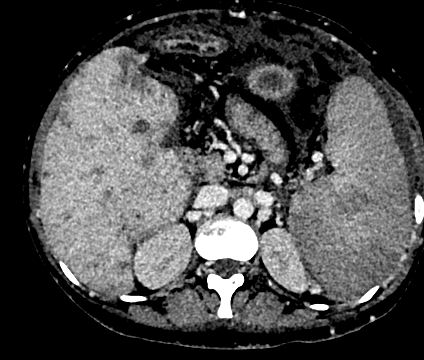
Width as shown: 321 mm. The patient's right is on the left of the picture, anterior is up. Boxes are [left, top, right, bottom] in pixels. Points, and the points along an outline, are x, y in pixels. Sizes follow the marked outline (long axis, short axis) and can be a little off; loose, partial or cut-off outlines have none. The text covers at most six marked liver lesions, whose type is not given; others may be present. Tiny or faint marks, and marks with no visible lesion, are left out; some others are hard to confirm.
Portal venous abdominal CT, axial slice, liver window.
FINDINGS: There are at least 11 marked areas on this slice; they are parts of at least ten liver lesions. (1a) Poorly enhancing, hypoattenuating part in the liver, at (130, 76). It is larger on the slices above. (2) 1.5 x 1.2 cm hypoattenuating focal lesion in the liver, within [132, 119, 151, 134]. (3) Hypoattenuating lesion in the right liver lobe, anteriorly, at (63, 117). This slice passes near its upper end. (4) Hypoattenuating focal lesion, 0.9 cm, in the liver, within [143, 154, 153, 164]. (5) Hypoattenuating lesion in the right liver lobe, posteriorly, at (122, 266). This slice passes near its lower end. (6) Hypoattenuating focal lesion in the liver, at (165, 125). Part 1a's attenuation is about 55 HU; the adjacent liver is about 95 HU.
Summary: Multiple liver lesions. All are hypoattenuating to the liver.